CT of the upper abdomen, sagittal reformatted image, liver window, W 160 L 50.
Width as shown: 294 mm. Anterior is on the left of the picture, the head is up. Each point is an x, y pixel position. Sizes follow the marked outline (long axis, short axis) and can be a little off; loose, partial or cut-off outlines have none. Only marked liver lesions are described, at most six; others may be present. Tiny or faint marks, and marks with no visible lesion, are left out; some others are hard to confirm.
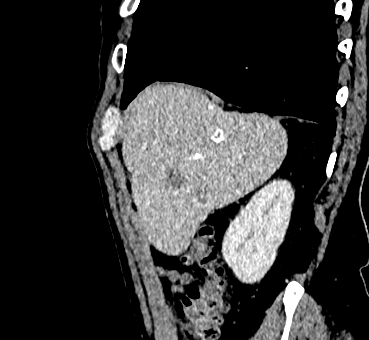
{"findings": "This plane shows at least two marked liver lesions. (1) Round hypoattenuating lesion, 18 x 16 mm, in the right liver lobe, at (174, 178). (2) Almost isoattenuating focal lesion in the right liver lobe, at (218, 135).", "appearance": "Lesion 1 measures about 50 HU against about 80 HU in the liver around it.", "impression": "Multiple liver lesions in the right lobe, up to 1.8 cm here."}